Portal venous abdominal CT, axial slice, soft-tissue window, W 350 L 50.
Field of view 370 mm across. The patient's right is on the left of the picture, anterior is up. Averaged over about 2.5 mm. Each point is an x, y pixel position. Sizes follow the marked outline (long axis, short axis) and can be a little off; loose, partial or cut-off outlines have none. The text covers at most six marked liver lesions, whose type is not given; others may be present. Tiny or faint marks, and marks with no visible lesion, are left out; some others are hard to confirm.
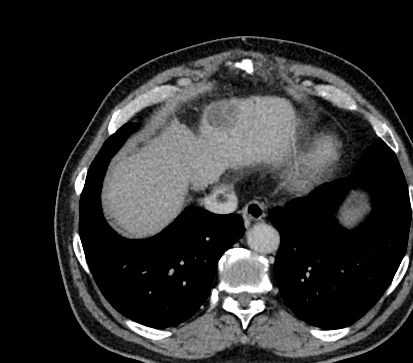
{"findings": "There is a hypoattenuating, poorly enhancing lesion in the liver, measuring about 30 by 25 mm.", "appearance": "It is hypoattenuating to the liver parenchyma by about 50 HU (40 versus 90 HU).", "impression": "Hypoattenuating, poorly enhancing lesion, 3.0 cm, in the liver."}